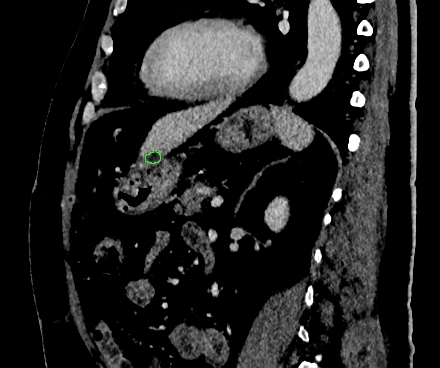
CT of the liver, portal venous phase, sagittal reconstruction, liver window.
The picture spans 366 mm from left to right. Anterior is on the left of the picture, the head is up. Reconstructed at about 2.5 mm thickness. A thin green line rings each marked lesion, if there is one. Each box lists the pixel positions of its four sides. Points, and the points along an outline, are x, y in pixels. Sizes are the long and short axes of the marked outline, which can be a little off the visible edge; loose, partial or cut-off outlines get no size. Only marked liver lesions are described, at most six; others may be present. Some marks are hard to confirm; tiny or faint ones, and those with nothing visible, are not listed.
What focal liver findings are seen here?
An ovoid hypoattenuating focal lesion is seen in the left lobe; it measures about 1.2 x 0.9 cm on this plane.
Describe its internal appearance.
Its attenuation is about 15 HU; the adjacent liver is about 90 HU.